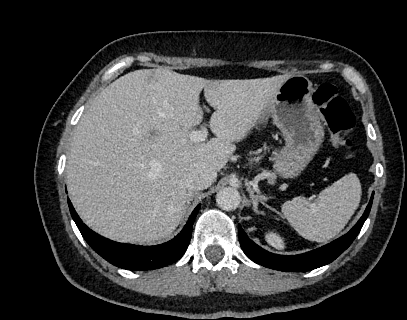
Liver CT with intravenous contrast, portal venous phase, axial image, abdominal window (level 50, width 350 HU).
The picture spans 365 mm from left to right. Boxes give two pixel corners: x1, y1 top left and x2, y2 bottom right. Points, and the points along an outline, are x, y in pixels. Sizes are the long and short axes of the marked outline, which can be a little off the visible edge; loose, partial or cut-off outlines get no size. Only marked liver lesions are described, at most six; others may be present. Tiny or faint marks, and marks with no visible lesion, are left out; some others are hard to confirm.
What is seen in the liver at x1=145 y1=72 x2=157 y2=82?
Rounded hypoattenuating focal lesion in the liver, about 12 by 10 mm. It is hypoattenuating to the liver parenchyma by about 25 HU (75 versus 100 HU).
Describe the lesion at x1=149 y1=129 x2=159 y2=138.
Hypoattenuating, poorly enhancing lesion in the liver, about 10 by 9 mm. Its attenuation is about 55 HU; the adjacent liver is about 95 HU.